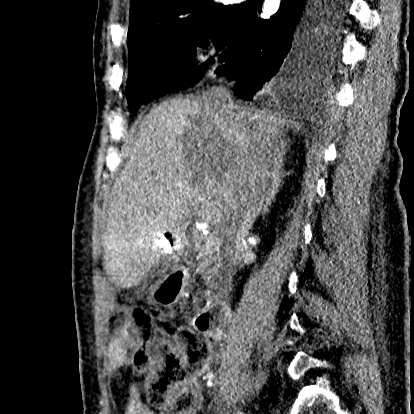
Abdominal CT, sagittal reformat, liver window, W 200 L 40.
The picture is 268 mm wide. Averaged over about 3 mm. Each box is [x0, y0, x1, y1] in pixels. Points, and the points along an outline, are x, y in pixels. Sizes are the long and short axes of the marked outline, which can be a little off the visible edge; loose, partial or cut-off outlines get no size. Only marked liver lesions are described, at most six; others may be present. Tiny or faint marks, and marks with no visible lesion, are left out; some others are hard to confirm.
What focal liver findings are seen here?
This plane shows a large mass lesion in the liver.
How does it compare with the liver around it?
Its outline is notched, as when neighboring lesions touch.
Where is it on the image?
It lies at (208, 156).